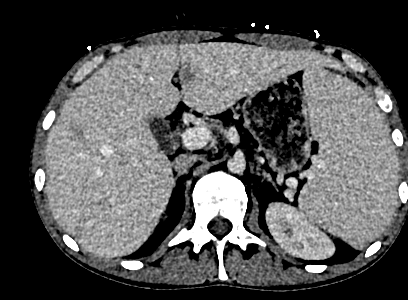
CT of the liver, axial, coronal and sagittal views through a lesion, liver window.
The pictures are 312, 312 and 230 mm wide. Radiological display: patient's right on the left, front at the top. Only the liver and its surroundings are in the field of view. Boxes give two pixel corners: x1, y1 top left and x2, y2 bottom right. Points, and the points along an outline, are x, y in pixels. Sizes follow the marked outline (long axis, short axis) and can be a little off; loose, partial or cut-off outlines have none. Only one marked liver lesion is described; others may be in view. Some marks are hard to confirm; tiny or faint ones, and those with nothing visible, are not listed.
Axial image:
There is a round hypoattenuating focal lesion in the liver, measuring about 1.2 x 1.2 cm. Its attenuation is about 65 HU; the adjacent liver is about 95 HU. Location on the image: x1=180 y1=67 x2=195 y2=82.
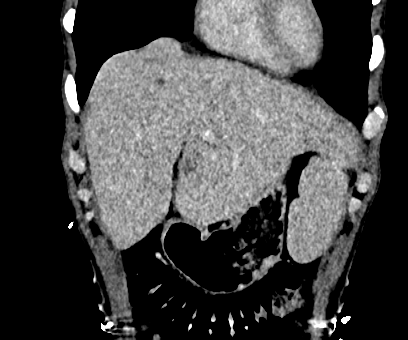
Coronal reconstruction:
Location on the image: (186, 168).
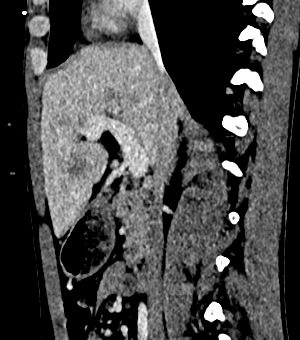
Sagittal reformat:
1.3 x 1.1 cm. It lies within x1=67 y1=161 x2=82 y2=175.
Summary: Round hypoattenuating focal lesion in the liver.